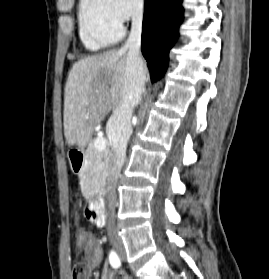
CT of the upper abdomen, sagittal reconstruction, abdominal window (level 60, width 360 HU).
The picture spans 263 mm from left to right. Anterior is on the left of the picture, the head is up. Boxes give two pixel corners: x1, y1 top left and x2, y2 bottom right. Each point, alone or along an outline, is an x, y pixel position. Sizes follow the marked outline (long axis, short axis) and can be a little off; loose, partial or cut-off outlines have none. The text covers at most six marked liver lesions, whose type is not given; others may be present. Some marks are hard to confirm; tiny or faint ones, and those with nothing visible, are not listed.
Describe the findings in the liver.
There is a hypoattenuating mass lesion in the liver.
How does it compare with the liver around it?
It is hypoattenuating to the liver parenchyma by about 25 HU (95 versus 120 HU).
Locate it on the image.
Location on the image: (99, 98).